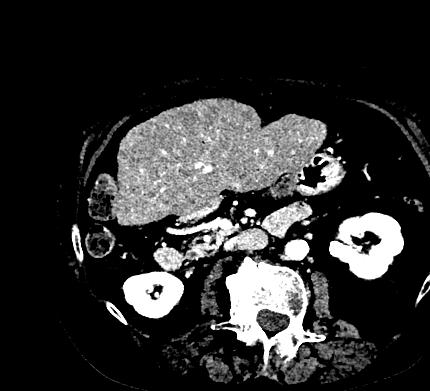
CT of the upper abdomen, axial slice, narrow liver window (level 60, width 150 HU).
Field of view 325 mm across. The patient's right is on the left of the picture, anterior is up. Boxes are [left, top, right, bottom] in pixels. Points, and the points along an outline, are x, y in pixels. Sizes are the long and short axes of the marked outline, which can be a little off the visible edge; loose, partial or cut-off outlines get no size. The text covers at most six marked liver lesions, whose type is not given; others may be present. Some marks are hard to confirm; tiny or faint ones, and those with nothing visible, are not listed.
This slice shows a faintly hypoattenuating lesion in the liver, about 1.1 x 0.9 cm. Its attenuation is about 60 HU; the adjacent liver is about 75 HU. It lies within [183, 112, 197, 123].